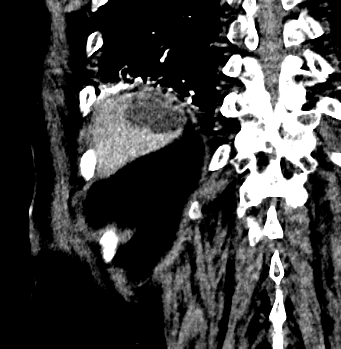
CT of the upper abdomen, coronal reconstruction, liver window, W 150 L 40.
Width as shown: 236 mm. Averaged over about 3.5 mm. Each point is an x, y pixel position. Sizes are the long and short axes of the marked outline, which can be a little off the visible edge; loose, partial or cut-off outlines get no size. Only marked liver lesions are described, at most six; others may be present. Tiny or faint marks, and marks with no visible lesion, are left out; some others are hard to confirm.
On this image: This plane shows an ovoid hypoattenuating lesion in the right liver lobe, about 3.9 x 2.7 cm. It measures about 10 HU against about 55 HU in the liver around it.
Conclusion: Ovoid hypoattenuating lesion, 3.9 cm, in the right liver lobe.